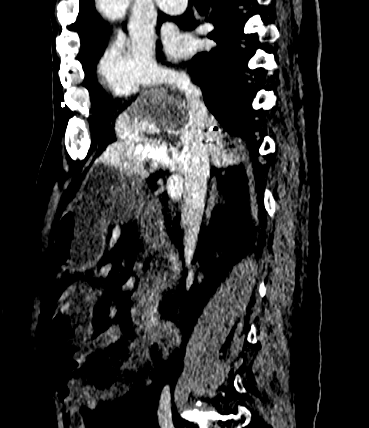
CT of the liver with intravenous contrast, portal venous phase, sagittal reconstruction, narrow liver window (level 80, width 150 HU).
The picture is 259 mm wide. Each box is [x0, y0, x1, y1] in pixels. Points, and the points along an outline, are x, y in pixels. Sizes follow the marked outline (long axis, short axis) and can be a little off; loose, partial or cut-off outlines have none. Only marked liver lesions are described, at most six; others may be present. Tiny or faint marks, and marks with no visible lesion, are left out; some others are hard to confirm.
- Findings: There is a large heterogeneous lesion in the liver.
- Position: (159, 114).
- Impression: Large heterogeneous lesion in the liver on this plane.